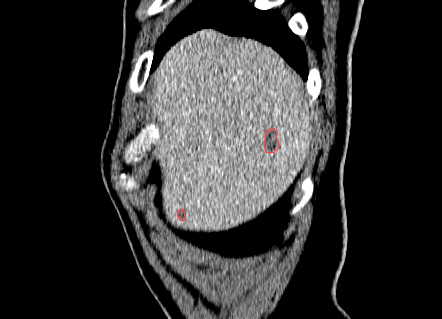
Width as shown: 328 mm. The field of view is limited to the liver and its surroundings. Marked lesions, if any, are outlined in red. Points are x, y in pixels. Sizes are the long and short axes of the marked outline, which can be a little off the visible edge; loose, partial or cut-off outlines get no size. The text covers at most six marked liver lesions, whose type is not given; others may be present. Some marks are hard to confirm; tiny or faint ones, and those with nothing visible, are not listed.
Portal venous CT of the liver, sagittal reformatted image, liver window, W 200 L 60.
Findings: This plane shows two marked liver lesions. (1) 17 x 10 mm hypoattenuating, poorly enhancing focal lesion in the right liver lobe, at (271, 143). (2) 7 x 4 mm hypoattenuating lesion in the right lobe, at (181, 213). Lesion 2 is too small to characterize. Lesion 1 measures about 40 HU against about 90 HU in the liver around it.
Impression: Multiple liver lesions in the right lobe, up to 1.7 cm here.